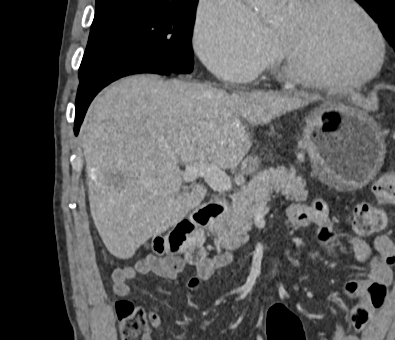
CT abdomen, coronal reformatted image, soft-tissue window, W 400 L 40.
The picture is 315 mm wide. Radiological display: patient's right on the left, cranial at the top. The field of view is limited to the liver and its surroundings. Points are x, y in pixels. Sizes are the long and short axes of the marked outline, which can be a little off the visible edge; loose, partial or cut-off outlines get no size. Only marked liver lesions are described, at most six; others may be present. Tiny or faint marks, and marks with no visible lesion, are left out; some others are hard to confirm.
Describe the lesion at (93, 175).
Hyperattenuating lesion in the right liver lobe. This plane passes near its edge.
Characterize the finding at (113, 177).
Hypoattenuating focal lesion in the right lobe, about 2.0 x 1.6 cm. Its attenuation is about 50 HU; the adjacent liver is about 80 HU.